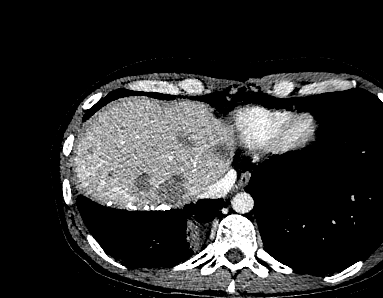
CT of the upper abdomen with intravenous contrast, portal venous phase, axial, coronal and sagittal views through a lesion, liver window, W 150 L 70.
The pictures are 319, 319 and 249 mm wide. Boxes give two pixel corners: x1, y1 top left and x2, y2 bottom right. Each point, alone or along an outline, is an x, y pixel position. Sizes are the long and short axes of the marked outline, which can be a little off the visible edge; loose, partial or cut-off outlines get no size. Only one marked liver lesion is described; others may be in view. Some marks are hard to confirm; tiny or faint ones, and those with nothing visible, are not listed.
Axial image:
This slice shows a hypoattenuating lesion mainly in the right lobe, about 3.0 x 2.3 cm. It is hypoattenuating to the liver parenchyma by about 30 HU (60 versus 90 HU). It lies within x1=156 y1=174 x2=186 y2=205.
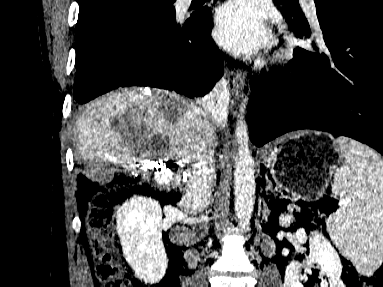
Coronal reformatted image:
2.9 x 2.4 cm. Its bounding box is x1=156 y1=92 x2=186 y2=124.
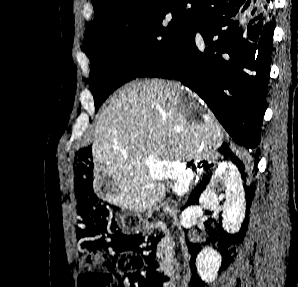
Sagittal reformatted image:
3.2 x 2.2 cm. Its bounding box is x1=176 y1=90 x2=206 y2=124.
Impression: The lesion has a longest axial diameter of 31 mm over all slices, spans 30 mm from top to bottom and holds about 9.3 mL.